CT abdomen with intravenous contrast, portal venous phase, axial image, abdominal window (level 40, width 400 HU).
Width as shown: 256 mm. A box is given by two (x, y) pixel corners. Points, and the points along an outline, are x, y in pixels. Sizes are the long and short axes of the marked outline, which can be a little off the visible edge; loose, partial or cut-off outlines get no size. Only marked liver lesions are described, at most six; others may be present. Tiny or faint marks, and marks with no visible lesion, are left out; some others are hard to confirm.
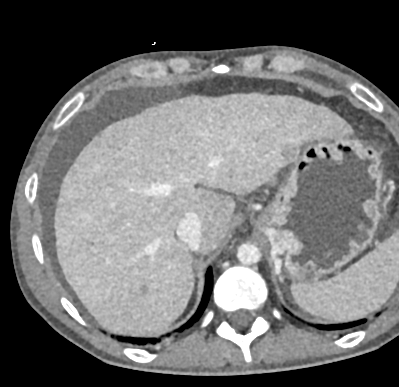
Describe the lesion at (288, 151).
Rounded hypoattenuating lesion in the left liver lobe, about 11 by 11 mm. It measures about 95 HU against about 135 HU in the liver around it.
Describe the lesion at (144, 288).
Hypoattenuating focal lesion in the right hepatic lobe, toward the back, about 6 mm. It is too small to characterize.